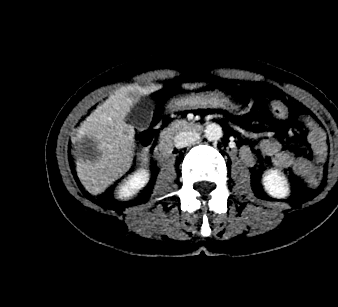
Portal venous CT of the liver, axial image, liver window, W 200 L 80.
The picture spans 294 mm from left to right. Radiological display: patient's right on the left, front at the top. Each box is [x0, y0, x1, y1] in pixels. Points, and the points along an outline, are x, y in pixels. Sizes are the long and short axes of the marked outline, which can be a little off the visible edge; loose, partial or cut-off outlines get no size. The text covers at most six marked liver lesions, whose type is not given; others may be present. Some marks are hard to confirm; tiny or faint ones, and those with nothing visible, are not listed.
{"findings": "Two marked liver lesions are seen on this slice. (1) Rounded hypoattenuating, poorly enhancing lesion, 24 by 21 mm, in the right liver lobe, outline 82,137 90,137 96,141 97,147 100,151 100,156 96,160 85,161 78,157 75,149 76,143. (2) Hypoattenuating focal lesion, in the liver, at (142, 84).", "appearance": "Lesion 1 measures about 50 HU against about 100 HU in the liver around it.", "impression": "Multiple liver lesions, up to 2.4 cm here."}